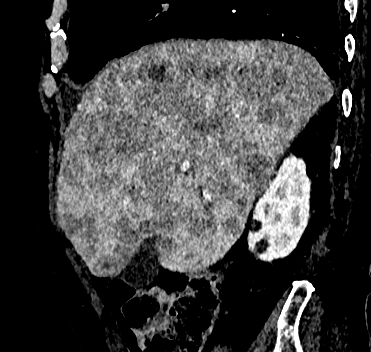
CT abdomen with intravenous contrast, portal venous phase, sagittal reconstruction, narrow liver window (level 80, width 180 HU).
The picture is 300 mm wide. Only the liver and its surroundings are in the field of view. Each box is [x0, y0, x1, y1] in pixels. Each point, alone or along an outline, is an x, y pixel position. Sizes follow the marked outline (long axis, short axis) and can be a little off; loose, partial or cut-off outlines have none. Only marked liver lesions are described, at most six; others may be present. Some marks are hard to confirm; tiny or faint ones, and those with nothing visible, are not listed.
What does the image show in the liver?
This plane shows at least nine marked areas, which belong to at least two liver lesions. (1a) Large hypoattenuating part, in the right lobe, at (253, 170). (1b) Large hypoattenuating part, mostly in the right hepatic lobe, at (127, 233). (1c) Large mildly hypoattenuating part, in the right lobe, at (273, 90). (1d) Large hypoattenuating part, in the liver, at (113, 135). (1e) Lobulated hypoattenuating part mainly in the right lobe, at (154, 184). (1f) 24 by 17 mm slightly hypoattenuating part in the liver, outline 70,157 76,158 82,167 81,180 78,185 75,186 68,185 62,175 63,164.
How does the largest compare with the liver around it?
Part 1a measures about 70 HU against about 90 HU in the liver around it. It enhances only in part, measuring from about 30 to 95 HU. It may consist of adjoining lesions.